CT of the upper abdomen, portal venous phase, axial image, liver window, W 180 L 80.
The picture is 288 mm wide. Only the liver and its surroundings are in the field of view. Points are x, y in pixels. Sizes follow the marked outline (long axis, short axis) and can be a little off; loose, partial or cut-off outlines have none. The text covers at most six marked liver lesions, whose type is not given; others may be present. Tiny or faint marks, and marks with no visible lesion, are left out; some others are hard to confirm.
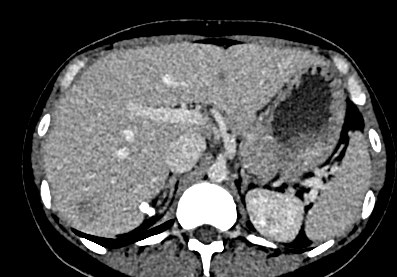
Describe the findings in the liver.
There is a rounded hypoattenuating focal lesion in the right lobe, toward the back. This slice passes near its upper end.
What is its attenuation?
It measures about 80 HU against about 100 HU in the liver around it.
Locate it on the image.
Position: (88, 207).